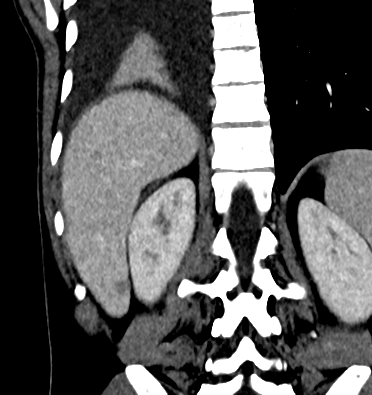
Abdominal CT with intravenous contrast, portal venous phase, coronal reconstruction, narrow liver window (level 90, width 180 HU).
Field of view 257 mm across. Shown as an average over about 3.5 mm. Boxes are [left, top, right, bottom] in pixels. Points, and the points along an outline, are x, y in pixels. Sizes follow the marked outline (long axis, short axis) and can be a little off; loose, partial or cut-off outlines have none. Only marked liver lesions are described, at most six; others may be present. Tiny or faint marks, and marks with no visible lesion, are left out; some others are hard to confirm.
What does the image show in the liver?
There is a rounded hypoattenuating focal lesion in the right hepatic lobe, measuring about 11 x 10 mm.
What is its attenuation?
It is hypoattenuating to the liver parenchyma by about 30 HU (80 versus 110 HU).
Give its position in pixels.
Outline: 120,281 127,282 128,291 125,294 119,294 116,290 115,283.